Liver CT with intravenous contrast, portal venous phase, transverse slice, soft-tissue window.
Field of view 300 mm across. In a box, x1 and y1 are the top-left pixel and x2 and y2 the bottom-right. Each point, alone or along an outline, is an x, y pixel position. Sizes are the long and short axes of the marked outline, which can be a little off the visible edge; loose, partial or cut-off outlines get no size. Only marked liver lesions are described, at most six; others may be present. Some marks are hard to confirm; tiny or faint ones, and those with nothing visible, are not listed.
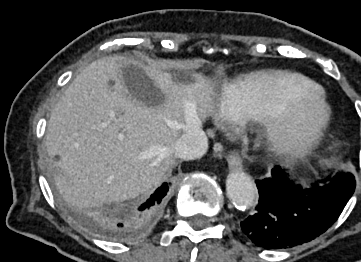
{"findings": "There are four marked areas on this slice; they are parts of three liver lesions. (1a) 46 by 22 mm hypoattenuating part in the liver, within x1=121 y1=64 x2=165 y2=107. (2) Hypoattenuating lesion in the left hepatic lobe, at (184, 74). (1b) Hypoattenuating part, 7 mm, in the liver, within x1=108 y1=80 x2=114 y2=88. (3) Hypoattenuating lesion, 6 mm, in the right lobe, within x1=53 y1=155 x2=60 y2=160. At this size, lesion 3 is too small to characterize.", "appearance": "Part 1a measures about 15 HU against about 85 HU in the liver around it.", "impression": "Multiple liver lesions in both lobes, up to 4.6 cm here. All are hypoattenuating to the liver."}